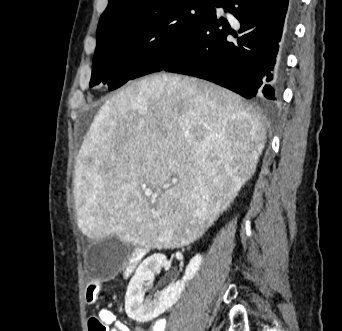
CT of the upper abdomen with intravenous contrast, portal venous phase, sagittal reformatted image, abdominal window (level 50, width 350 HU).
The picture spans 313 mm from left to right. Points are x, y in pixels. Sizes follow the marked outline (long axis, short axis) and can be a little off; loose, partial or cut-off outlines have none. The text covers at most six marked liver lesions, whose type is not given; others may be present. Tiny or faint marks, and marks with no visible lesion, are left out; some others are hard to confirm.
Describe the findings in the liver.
This plane shows eight marked areas, which belong to three liver lesions. (1a) Large lobulated hypoattenuating part, in the liver, at (108, 157). (2a) Hypoattenuating part, in the right liver lobe, toward the back, at (238, 131). (2b) Large hypoattenuating part in the right liver lobe, at (217, 198). (1b) Part with heterogeneous enhancement, in the liver, at (104, 201). (2c) Hypoattenuating part in the right liver lobe, at (178, 106). (2d) Hypoattenuating part, 16 by 14 mm, in the right lobe, at (198, 131).
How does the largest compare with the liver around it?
Part 1a measures about 110 HU against about 130 HU in the liver around it. It could be a cluster of lesions or two adjacent lesions that have merged.